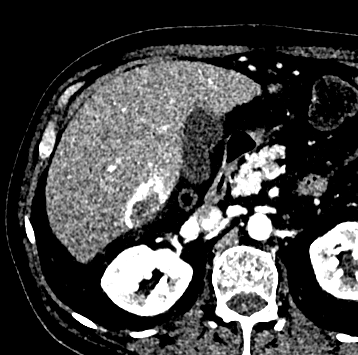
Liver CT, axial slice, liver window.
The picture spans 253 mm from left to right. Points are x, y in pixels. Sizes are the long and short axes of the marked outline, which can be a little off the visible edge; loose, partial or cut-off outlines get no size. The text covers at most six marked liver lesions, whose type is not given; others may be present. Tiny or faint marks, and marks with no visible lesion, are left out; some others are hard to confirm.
On this image: There is a heterogeneous mass lesion in the right liver lobe. This slice passes near its lower end. It is heterogeneous, ranging from about 25 to 135 HU. It lies at (151, 200).
Summary: Heterogeneous mass lesion in the right liver lobe.